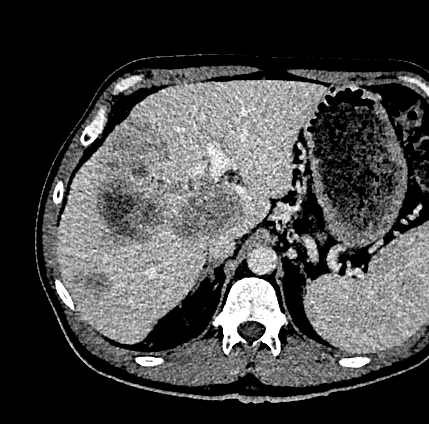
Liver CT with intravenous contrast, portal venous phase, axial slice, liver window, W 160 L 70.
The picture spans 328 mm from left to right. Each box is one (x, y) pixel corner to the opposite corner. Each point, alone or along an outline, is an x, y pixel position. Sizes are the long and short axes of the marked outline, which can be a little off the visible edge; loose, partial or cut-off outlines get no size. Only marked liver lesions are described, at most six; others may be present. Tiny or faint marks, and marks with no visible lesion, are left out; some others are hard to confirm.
Description: There are three marked areas on this slice; they are parts of two liver lesions. (1a) Poorly enhancing, hypoattenuating part in the liver, 11.4 x 4.6 cm overall, within (97, 178) to (244, 242). (1b) Faintly hypoattenuating part, mostly in the right hepatic lobe, at (133, 141). (2) Oval hypoattenuating lesion in the right lobe, toward the back, at (98, 281). It is larger on the slices below. Part 1a is hypoattenuating to the liver parenchyma by about 30 HU (60 versus 90 HU). Its outline is notched, as when neighboring lesions touch.
Conclusion: Multiple liver lesions in both lobes, up to 11.4 cm here. All are hypoattenuating to the liver.